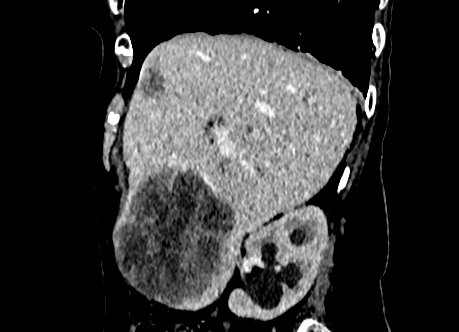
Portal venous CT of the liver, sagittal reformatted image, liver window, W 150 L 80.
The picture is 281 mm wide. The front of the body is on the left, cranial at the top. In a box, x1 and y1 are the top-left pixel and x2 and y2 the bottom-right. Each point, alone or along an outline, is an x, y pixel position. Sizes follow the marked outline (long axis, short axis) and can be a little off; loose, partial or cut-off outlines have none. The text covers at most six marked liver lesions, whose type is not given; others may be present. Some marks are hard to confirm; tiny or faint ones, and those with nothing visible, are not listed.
Two focal liver lesions are marked on this plane. (1) 85 x 72 mm hypoattenuating, poorly enhancing lesion in the right hepatic lobe, abutting the liver capsule, outline 162,168 196,173 212,191 221,196 232,211 232,228 223,242 219,271 199,297 176,305 165,305 160,298 146,298 143,290 136,284 130,284 129,277 122,277 117,262 116,232 119,224 128,220 133,196 139,186. (2) 19 x 14 mm hypoattenuating lesion in the right lobe, outline 150,67 159,70 159,73 164,80 163,91 157,97 145,97 142,91 142,82 147,69. Lesion 1 is hypoattenuating to the liver parenchyma by about 55 HU (45 versus 100 HU).